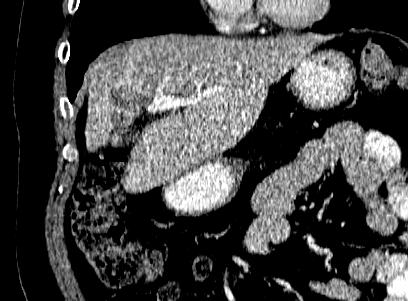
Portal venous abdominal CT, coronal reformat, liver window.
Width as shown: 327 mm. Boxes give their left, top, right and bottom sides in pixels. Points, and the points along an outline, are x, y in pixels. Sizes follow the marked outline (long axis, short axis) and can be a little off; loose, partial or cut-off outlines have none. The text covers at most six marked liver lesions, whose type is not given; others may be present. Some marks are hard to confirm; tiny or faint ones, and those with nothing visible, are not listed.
FINDINGS: A hypoattenuating lesion is seen in the right hepatic lobe. Its attenuation is about 60 HU; the adjacent liver is about 95 HU. It is partially enhancing, ranging from about 30 to 100 HU. Position: (125, 103).
Summary: Hypoattenuating lesion in the right hepatic lobe.